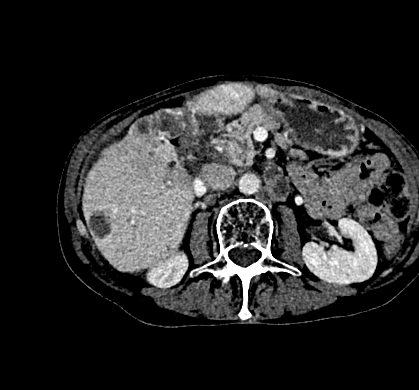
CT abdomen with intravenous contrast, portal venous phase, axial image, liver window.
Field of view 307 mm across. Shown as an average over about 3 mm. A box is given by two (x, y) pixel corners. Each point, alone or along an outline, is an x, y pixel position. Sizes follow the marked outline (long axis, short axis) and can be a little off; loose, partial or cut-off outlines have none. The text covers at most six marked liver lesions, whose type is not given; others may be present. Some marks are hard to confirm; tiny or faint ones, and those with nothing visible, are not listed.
{"findings": "Two focal liver lesions are marked on this slice. (1) Hypoattenuating lesion, in the liver, at (155, 129). (2) 20 x 16 mm hypoattenuating, poorly enhancing lesion in the right lobe, within (88, 212)-(110, 237).", "appearance": "Lesion 1 measures about 60 HU against about 90 HU in the liver around it. It enhances only in part, measuring from about 35 to 100 HU.", "impression": "Multiple liver lesions."}